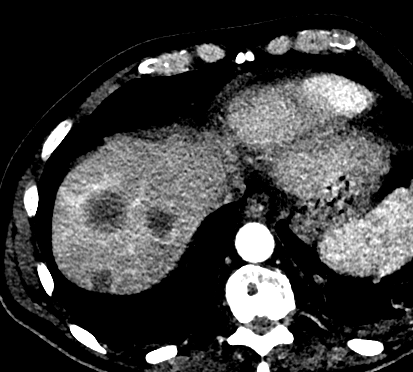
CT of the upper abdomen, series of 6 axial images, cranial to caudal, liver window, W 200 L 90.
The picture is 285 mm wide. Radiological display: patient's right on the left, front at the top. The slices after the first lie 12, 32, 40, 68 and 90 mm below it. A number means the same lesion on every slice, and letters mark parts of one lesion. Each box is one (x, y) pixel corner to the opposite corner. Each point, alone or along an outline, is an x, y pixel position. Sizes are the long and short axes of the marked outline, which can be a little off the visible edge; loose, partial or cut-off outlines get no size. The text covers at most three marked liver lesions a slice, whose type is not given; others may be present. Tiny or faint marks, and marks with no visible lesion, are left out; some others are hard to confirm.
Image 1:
Three marked liver lesions are seen on this slice. (1) 31 x 28 mm rounded hypoattenuating lesion in the right lobe, within (85, 191) to (126, 231). (2) 21 x 21 mm round hypoattenuating lesion in the right lobe, within (147, 208) to (175, 236). (3) Hypoattenuating lesion, 14 x 12 mm, in the right hepatic lobe, toward the back, within (93, 270) to (111, 287). Lesion 1 measures about 55 HU against about 115 HU in the liver around it.
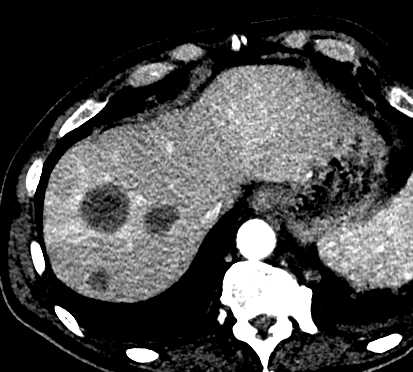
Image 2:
This slice shows three marked liver lesions. (1) Round hypoattenuating lesion, 35 x 33 mm, in the right hepatic lobe, within (80, 184) to (129, 232). (2) 25 x 20 mm hypoattenuating focal lesion in the right liver lobe, within (144, 205) to (178, 233). (3) 17 x 15 mm round hypoattenuating lesion in the right liver lobe, toward the back, within (88, 268) to (109, 292). Lesion 1's attenuation is about 40 HU; the adjacent liver is about 120 HU. Its margin is well defined.
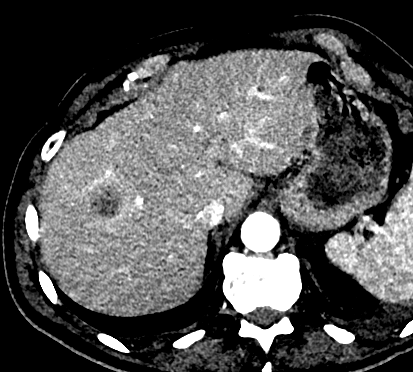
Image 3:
(1) Rounded hypoattenuating lesion in the right hepatic lobe. This slice passes near its lower end. Its attenuation is about 60 HU; the adjacent liver is about 120 HU. Position: (107, 204).
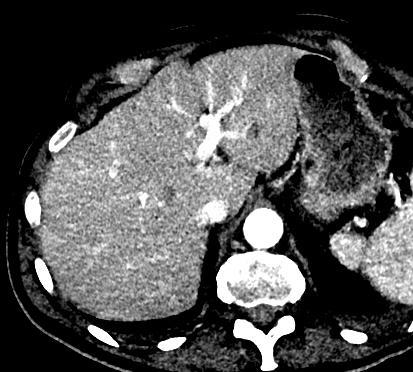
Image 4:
At least two marked liver lesions are seen on this slice. (4) 8 mm hypoattenuating lesion in the left lobe, within (248, 126) to (258, 137). (5) 8 x 6 mm hypoattenuating lesion in the right hepatic lobe, within (165, 188) to (173, 199). At this size, lesion 4 is too small to characterize.
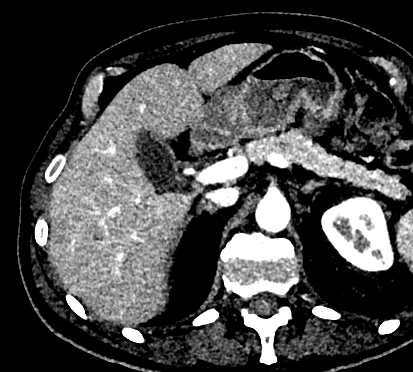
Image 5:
(6) There is a hypoattenuating lesion in the right hepatic lobe. It is larger on the slices above. Position: (97, 237).
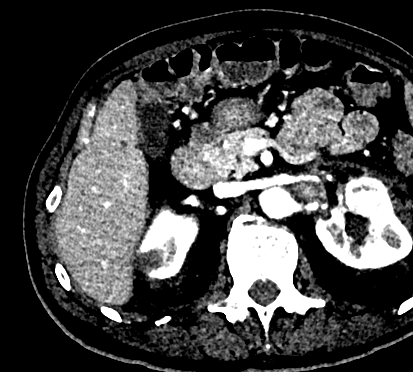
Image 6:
(7) A hypoattenuating lesion is seen in the right liver lobe; it measures about 4 mm on this slice. It is too small to characterize. Position: (121, 141) to (126, 146).
Summary: These slices show seven marked liver lesions in both lobes. The largest has a longest axial diameter of 35 mm over all slices, spans 43 mm from top to bottom and holds about 27 mL.